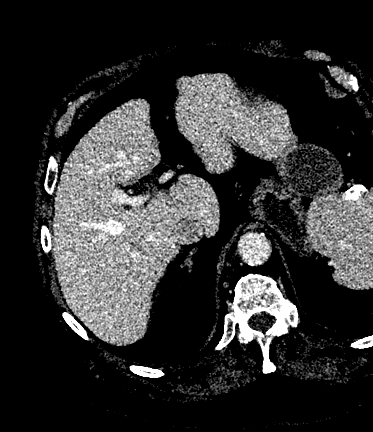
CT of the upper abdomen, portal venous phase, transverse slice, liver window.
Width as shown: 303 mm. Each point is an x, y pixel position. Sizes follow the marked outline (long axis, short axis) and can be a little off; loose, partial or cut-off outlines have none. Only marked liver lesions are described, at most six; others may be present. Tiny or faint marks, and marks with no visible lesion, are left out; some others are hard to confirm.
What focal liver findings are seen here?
There is a hypoattenuating, poorly enhancing lesion in the left lobe, measuring about 5.2 x 4.1 cm.
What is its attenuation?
It is hypoattenuating to the liver parenchyma by about 75 HU (45 versus 120 HU).